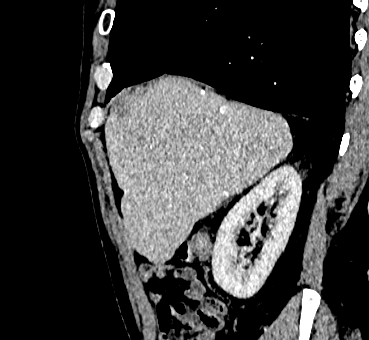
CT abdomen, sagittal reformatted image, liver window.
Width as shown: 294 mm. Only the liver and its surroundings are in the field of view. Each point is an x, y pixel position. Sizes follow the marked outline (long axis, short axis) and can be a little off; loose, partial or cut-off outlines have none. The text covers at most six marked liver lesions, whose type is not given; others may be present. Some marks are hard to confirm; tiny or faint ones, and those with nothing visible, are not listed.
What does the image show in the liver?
A round hypoattenuating lesion is seen in the liver; it measures about 1.6 x 1.3 cm on this plane.
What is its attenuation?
Its attenuation is about 50 HU; the adjacent liver is about 75 HU.
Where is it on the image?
Position: (119, 108).